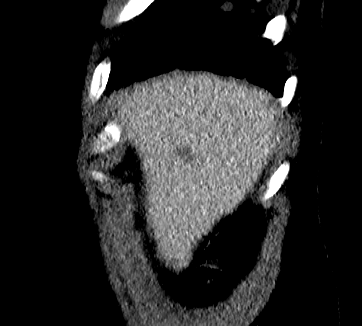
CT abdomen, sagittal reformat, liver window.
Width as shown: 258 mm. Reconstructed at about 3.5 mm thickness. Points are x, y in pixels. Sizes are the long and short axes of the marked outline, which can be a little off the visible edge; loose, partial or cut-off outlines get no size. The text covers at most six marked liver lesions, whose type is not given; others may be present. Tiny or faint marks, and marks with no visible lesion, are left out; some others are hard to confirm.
FINDINGS: This plane shows an ovoid hypoattenuating lesion in the right hepatic lobe, about 15 x 11 mm. Its attenuation is about 70 HU; the adjacent liver is about 100 HU.
Summary: Ovoid hypoattenuating lesion in the right hepatic lobe, 1.5 cm on this plane.